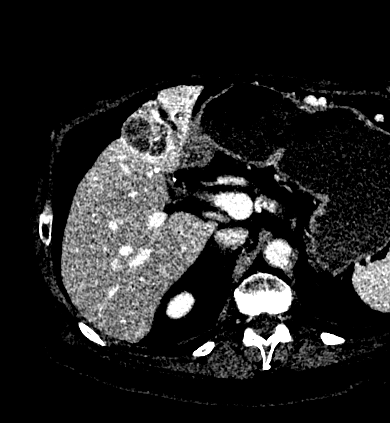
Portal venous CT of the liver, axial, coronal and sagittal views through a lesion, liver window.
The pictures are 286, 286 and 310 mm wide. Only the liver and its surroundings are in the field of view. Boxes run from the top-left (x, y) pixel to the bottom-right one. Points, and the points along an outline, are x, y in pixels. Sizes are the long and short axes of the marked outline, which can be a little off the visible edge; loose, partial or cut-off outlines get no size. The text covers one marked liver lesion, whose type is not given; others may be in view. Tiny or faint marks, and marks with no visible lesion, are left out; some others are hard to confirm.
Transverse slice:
A hypoattenuating lesion is seen in the liver; it measures about 35 x 30 mm on this slice. Its attenuation is about 70 HU; the adjacent liver is about 120 HU. It is partially enhancing, ranging from about 35 to 130 HU. Location on the image: (123, 109) to (166, 155).
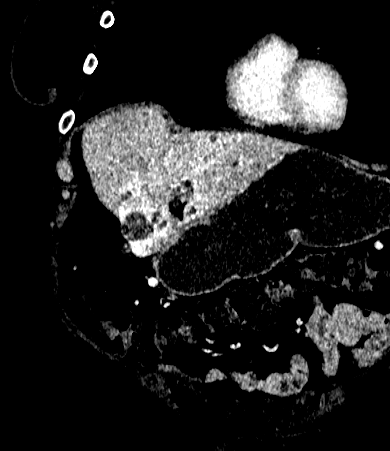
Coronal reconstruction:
Location on the image: (138, 226).
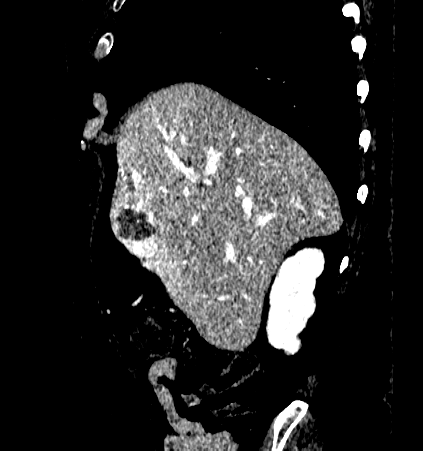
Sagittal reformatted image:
29 x 23 mm. It lies within (117, 209) to (154, 239).
Conclusion: Hypoattenuating lesion in the liver.